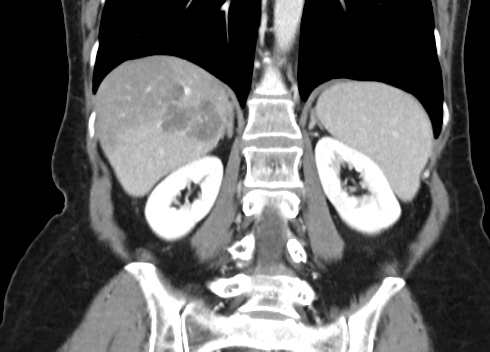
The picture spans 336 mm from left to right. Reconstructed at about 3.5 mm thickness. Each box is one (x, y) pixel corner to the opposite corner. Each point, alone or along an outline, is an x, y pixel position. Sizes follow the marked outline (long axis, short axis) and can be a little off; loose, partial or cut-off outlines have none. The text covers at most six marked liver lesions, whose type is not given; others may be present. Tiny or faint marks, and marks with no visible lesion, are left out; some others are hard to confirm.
Abdominal CT, coronal reconstruction, soft-tissue window.
Description: This plane shows a hypoattenuating mass lesion mostly in the right hepatic lobe, about 4.7 x 3.6 cm overall. It is hypoattenuating to the liver parenchyma by about 30 HU (70 versus 100 HU). Its attenuation is heterogeneous, from about 50 to 105 HU. It may consist of adjoining lesions. Outline: 175,85 181,86 183,89 183,95 179,101 180,104 190,104 203,99 214,104 222,123 220,133 216,139 211,142 200,142 199,140 189,138 183,130 166,132 163,129 164,114 168,106 173,103 168,97 168,92.
Impression: Hypoattenuating mass lesion mostly in the right hepatic lobe, 4.7 cm on this plane.